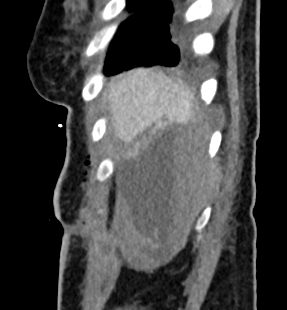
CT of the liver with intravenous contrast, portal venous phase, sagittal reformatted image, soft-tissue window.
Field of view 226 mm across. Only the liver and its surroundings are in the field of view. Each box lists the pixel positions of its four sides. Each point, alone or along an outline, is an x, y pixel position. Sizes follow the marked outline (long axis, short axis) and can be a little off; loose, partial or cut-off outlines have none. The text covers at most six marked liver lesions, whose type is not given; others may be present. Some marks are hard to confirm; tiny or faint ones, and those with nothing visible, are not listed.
- Findings: A large hypoattenuating mass lesion is seen in the right hepatic lobe, subcapsular.
- Appearance: It is hypoattenuating to the liver parenchyma by about 80 HU (45 versus 125 HU). It enhances only in part, measuring from about 20 to 70 HU.
- Position: (166, 187).
- Impression: Large hypoattenuating mass lesion in the right hepatic lobe on this plane.